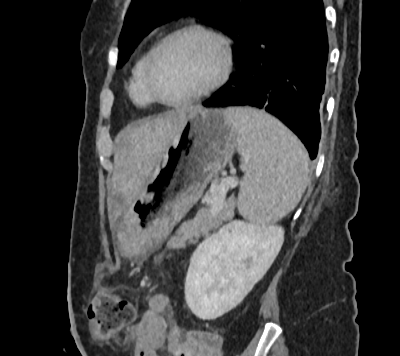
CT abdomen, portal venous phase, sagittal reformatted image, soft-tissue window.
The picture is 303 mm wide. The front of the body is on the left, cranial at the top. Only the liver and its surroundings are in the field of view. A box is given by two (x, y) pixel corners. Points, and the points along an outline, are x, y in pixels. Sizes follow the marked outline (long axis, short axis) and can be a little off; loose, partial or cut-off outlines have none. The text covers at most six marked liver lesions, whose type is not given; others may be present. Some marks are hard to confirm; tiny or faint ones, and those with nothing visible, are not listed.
- Findings: There is a round hypoattenuating focal lesion in the left lobe, measuring about 14 by 14 mm.
- Appearance: It is hypoattenuating to the liver parenchyma by about 30 HU (40 versus 70 HU).
- Position: Its bounding box is (109, 193)-(125, 210).
- Impression: Round hypoattenuating focal lesion in the left lobe, up to 1.4 cm here.